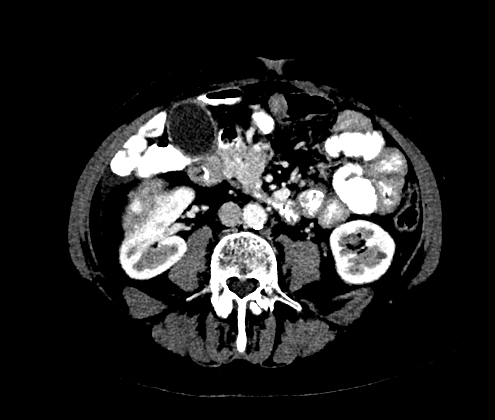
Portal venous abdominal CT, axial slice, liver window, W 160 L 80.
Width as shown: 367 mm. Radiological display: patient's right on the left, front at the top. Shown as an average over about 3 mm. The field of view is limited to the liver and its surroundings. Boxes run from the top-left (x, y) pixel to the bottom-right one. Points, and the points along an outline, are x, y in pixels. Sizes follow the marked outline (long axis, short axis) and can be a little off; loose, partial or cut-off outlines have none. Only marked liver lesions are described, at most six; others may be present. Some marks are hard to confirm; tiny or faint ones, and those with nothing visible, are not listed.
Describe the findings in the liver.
Hyperattenuating lesion in the right lobe.
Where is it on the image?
Location on the image: (134, 205).